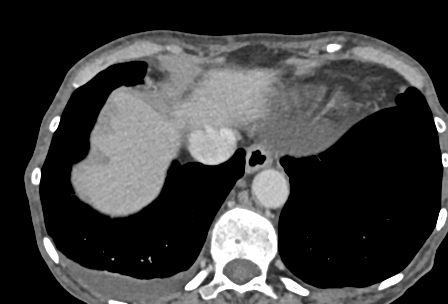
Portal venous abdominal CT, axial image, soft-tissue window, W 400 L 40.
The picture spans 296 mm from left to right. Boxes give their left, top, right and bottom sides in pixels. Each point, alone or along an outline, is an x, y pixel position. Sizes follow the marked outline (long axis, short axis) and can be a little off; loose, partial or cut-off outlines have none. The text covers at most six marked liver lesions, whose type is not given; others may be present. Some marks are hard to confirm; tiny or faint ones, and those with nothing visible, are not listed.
{"findings": "This slice shows a hypoattenuating, poorly enhancing lesion in the right hepatic lobe.", "appearance": "It is hypoattenuating to the liver parenchyma by about 40 HU (60 versus 100 HU).", "position": "It lies at (102, 159).", "impression": "Hypoattenuating, poorly enhancing lesion in the right hepatic lobe on this slice."}